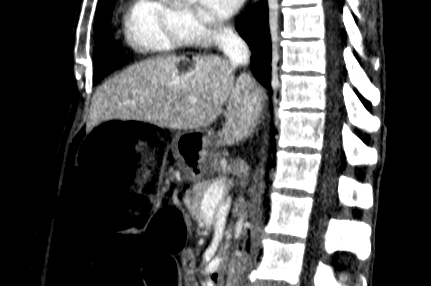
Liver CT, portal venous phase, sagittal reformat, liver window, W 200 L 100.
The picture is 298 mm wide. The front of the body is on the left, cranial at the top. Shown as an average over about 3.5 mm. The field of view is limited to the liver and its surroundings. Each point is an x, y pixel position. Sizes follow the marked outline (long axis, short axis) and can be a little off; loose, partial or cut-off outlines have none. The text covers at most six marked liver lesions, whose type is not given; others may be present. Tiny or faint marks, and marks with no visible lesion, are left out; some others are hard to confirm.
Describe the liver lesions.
This plane shows an ovoid hypoattenuating lesion in the left lobe, about 1.5 x 1.2 cm.
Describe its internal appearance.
It measures about 60 HU against about 135 HU in the liver around it. It is well circumscribed.